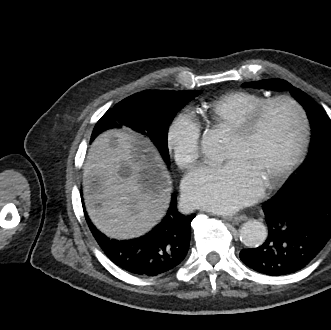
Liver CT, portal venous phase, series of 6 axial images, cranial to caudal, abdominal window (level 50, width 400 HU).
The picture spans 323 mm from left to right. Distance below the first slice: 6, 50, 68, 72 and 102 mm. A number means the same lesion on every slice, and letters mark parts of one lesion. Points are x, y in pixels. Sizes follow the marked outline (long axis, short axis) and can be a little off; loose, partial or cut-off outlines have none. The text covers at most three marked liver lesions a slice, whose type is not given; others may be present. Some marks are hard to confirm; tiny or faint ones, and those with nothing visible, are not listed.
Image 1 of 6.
This slice shows five marked liver lesions. (1) Hypoattenuating mass lesion, 6.0 x 4.2 cm, mainly in the right lobe, at (144, 166). (2) 2.3 x 2.2 cm hypoattenuating, poorly enhancing focal lesion in the right hepatic lobe, at (94, 183). (3) Round hypoattenuating focal lesion, 1.2 x 1.1 cm, in the right liver lobe, at (113, 142). Lesion 1's attenuation is about 25 HU; the adjacent liver is about 75 HU.
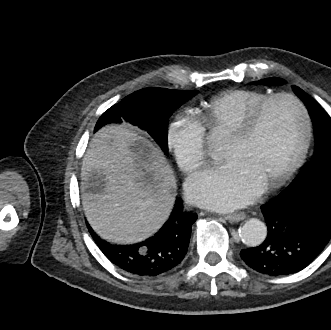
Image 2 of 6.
Three marked liver lesions are seen on this slice. (1) 5.7 x 3.0 cm poorly enhancing, hypoattenuating lesion mostly in the right hepatic lobe, at (145, 160). (2) Hypoattenuating lesion, 2.6 x 2.5 cm, in the right lobe, at (95, 182). (3) Hypoattenuating lesion, in the right hepatic lobe, at (111, 142). This slice passes near its lower end. Lesion 1 is hypoattenuating to the liver parenchyma by about 40 HU (35 versus 75 HU).
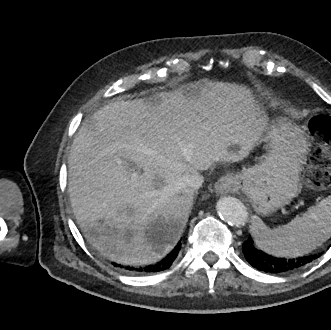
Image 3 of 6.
This slice shows seven marked areas, which belong to six liver lesions. (4a) Hypoattenuating, poorly enhancing part, 9.6 x 3.9 cm overall, mainly in the right lobe, at (160, 231). (5) Poorly enhancing, hypoattenuating lesion, in the left lobe, subcapsular, at (195, 90). This slice passes near its upper end. (6) Rounded poorly enhancing, hypoattenuating lesion, 1.5 x 1.4 cm, in the right hepatic lobe, at (158, 182). Part 4a measures about 35 HU against about 80 HU in the liver around it. It may consist of adjoining lesions.
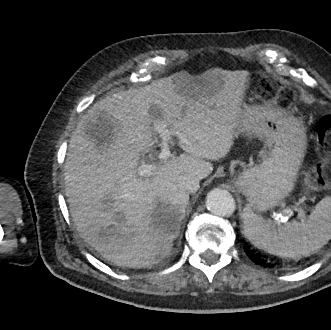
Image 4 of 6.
There are five marked areas on this slice; they are parts of four liver lesions. (5) Hypoattenuating mass lesion, in the left hepatic lobe, at (198, 84). (7) 4.5 x 3.8 cm rounded hypoattenuating, poorly enhancing mass in the right lobe, at (101, 129). (4a) Poorly enhancing, hypoattenuating part, 4.4 x 3.4 cm, mostly in the right hepatic lobe, at (165, 218). Lesion 5's attenuation is about 30 HU; the adjacent liver is about 75 HU. Its attenuation is heterogeneous, from about -100 to 45 HU.
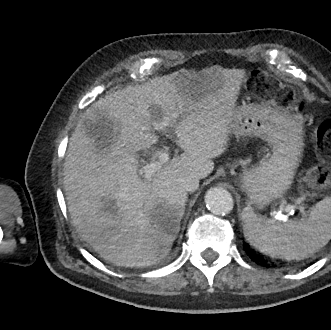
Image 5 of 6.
This slice shows five marked areas, which belong to four liver lesions. (5) Ovoid hypoattenuating mass lesion, 5.1 x 3.6 cm, in the left lobe, at (196, 84). (7) 4.6 x 3.9 cm hypoattenuating mass lesion in the right liver lobe, at (103, 130). (4a) 4.8 x 3.3 cm poorly enhancing, hypoattenuating part mostly in the right hepatic lobe, subcapsular, at (164, 218). Lesion 5's attenuation is about 30 HU; the adjacent liver is about 75 HU.
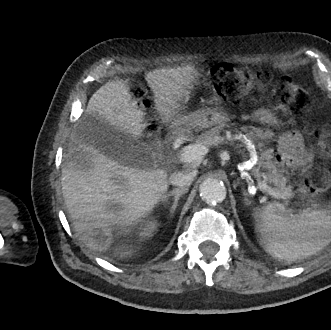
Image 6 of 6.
There are four marked areas on this slice; they are parts of three liver lesions. (8) Rounded hypoattenuating, poorly enhancing mass lesion, 3.2 x 2.9 cm, in the right hepatic lobe, at (79, 158). (4a) Round hypoattenuating part, in the right hepatic lobe, toward the back, at (99, 236). It is larger on the slices above. (9) Poorly enhancing, hypoattenuating lesion in the right liver lobe, at (121, 184). Lesion 8 is hypoattenuating to the liver parenchyma by about 45 HU (35 versus 80 HU).
Conclusion: More than 15 liver lesions are marked in the scan in both lobes. The largest spans 103 mm transverse, 63 mm anteroposterior and 94 mm craniocaudal, volume about 140 mL.